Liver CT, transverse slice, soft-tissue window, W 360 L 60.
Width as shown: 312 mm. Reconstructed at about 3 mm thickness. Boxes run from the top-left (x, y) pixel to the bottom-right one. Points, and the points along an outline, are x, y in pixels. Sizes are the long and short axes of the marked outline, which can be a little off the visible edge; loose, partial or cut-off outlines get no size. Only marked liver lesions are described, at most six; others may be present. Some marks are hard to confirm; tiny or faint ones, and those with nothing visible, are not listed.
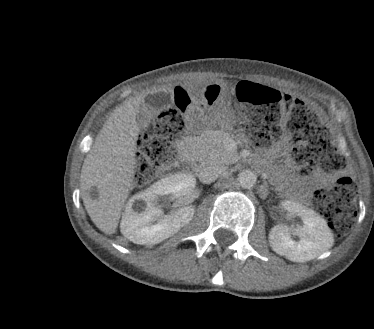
A round hypoattenuating lesion is seen in the right liver lobe; it measures about 1.2 x 1.0 cm on this slice. It is hypoattenuating to the liver parenchyma by about 60 HU (30 versus 90 HU). Its margin is well defined. Position: (87, 186) to (99, 199).